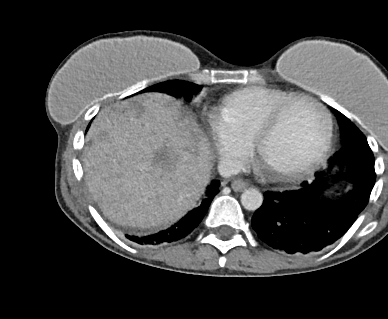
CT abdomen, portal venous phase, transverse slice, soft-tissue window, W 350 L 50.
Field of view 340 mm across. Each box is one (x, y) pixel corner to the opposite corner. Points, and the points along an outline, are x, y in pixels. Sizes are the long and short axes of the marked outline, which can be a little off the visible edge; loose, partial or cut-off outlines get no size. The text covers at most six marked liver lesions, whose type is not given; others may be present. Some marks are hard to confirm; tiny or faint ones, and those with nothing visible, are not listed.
Three marked liver lesions are seen on this slice. (1) Hypoattenuating lesion, 27 by 25 mm, mostly in the right hepatic lobe, outline 166,143 170,143 181,156 181,159 176,168 169,172 163,171 153,166 152,164 153,153. (2) 16 by 12 mm hypoattenuating lesion in the right lobe, outline 132,101 139,102 144,108 143,113 139,117 136,117 129,108 129,105. (3) Hypoattenuating lesion, in the liver, at (183, 116). This slice passes near its upper end. Lesion 1 is hypoattenuating to the liver parenchyma by about 30 HU (55 versus 85 HU).